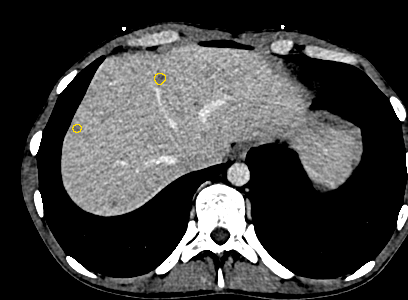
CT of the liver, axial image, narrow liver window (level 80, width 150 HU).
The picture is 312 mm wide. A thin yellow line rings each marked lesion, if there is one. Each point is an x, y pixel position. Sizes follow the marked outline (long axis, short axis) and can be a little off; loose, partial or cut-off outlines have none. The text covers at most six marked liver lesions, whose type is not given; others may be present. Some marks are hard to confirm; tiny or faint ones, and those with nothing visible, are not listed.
Findings: Two focal liver lesions are marked on this slice. (1) Hypoattenuating lesion, 8 mm, in the liver, at (159, 78). (2) 6 mm hypoattenuating focal lesion in the right hepatic lobe, at (76, 128). Both are too small to characterize.
Summary: Multiple liver lesions, up to 8 mm here.